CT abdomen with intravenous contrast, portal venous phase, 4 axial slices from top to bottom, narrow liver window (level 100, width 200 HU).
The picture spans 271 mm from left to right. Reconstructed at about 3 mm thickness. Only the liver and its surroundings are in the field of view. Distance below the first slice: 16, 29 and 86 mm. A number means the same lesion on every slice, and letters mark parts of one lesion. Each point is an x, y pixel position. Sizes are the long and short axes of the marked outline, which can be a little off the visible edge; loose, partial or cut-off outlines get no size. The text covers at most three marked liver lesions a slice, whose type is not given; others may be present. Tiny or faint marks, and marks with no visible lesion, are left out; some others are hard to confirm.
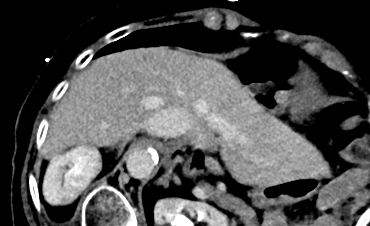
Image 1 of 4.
No focal liver lesion is marked on this slice. The liver measures about 120 HU.
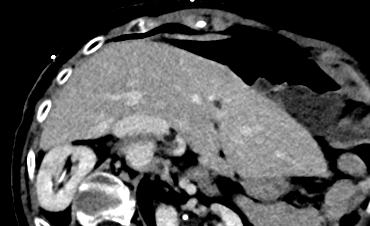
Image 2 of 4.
(1) Hypoattenuating focal lesion in the left liver lobe, about 7 mm. It is too small to characterize. It lies at (217, 103).
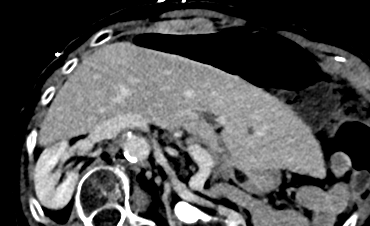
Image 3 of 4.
(2) A hypoattenuating lesion is seen in the left liver lobe; it measures about 6 mm on this slice. It is too small to characterize. It lies at (250, 130).
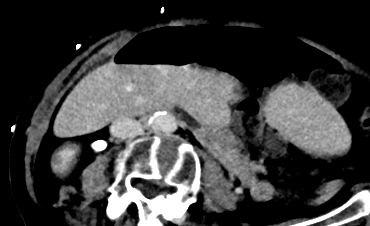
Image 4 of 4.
No liver lesion is outlined on this slice. The liver measures about 120 HU.
Summary: The scan holds two marked liver lesions in the left lobe.